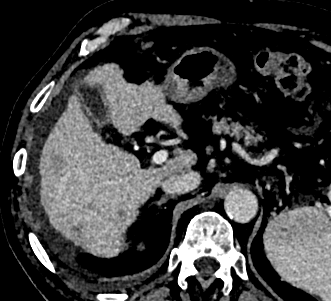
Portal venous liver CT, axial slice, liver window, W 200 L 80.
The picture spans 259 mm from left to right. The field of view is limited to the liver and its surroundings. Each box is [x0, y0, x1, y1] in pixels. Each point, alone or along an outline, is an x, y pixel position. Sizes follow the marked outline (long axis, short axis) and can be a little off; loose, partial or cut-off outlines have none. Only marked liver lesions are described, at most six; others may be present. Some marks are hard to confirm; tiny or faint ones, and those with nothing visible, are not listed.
This slice shows at least two marked liver lesions. (1) Rounded hypoattenuating lesion, 15 x 14 mm, in the right hepatic lobe, within [49, 153, 65, 171]. (2) Hypoattenuating lesion, 7 mm, in the right liver lobe, toward the back, within [72, 226, 80, 232]. Lesion 1 is hypoattenuating to the liver parenchyma by about 20 HU (80 versus 100 HU).